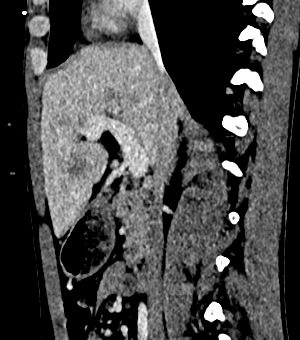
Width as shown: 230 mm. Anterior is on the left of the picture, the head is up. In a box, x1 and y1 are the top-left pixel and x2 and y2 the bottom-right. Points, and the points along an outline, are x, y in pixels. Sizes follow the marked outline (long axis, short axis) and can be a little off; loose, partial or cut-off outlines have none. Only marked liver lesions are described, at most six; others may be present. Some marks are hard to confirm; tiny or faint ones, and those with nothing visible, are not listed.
CT of the liver, sagittal reformatted image, liver window, W 150 L 80.
Description: Hypoattenuating lesion in the liver, about 1.3 x 1.1 cm. Its attenuation is about 65 HU; the adjacent liver is about 95 HU. Its outline runs through 76,161 81,163 82,171 80,174 70,175 67,171 68,167 71,163.
Conclusion: Hypoattenuating lesion, 1.3 cm, in the liver.